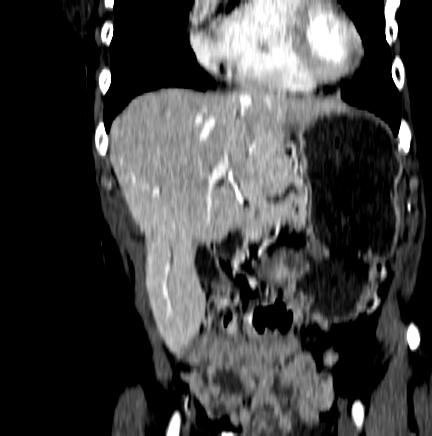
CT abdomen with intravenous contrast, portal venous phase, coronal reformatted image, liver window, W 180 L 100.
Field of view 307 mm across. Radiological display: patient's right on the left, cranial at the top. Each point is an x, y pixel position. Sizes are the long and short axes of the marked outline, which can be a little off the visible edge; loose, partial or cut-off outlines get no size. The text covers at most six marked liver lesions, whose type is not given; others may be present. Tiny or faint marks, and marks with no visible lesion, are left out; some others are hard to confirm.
Hypoattenuating focal lesion in the left lobe. Its attenuation is about 70 HU; the adjacent liver is about 115 HU. It lies at (290, 131).